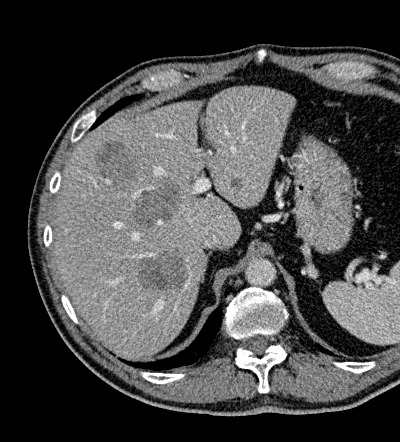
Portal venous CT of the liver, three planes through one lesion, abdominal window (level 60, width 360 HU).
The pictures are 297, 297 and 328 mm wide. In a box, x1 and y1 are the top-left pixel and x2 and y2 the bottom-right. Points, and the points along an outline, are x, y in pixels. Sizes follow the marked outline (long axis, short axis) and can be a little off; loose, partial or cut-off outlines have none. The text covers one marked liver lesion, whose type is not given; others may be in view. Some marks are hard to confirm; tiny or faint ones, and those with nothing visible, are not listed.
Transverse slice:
There is a poorly enhancing, hypoattenuating lesion mostly in the right hepatic lobe, measuring about 4.3 x 2.9 cm. It is hypoattenuating to the liver parenchyma by about 35 HU (55 versus 90 HU). Outline: 164,178 172,180 179,186 181,193 179,205 173,211 171,217 168,220 158,221 149,228 141,227 135,222 132,216 135,201 143,191 155,189 159,181.
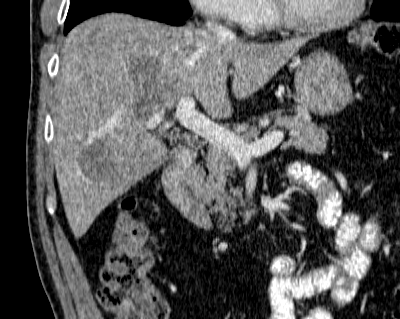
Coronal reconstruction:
4.9 x 3.8 cm overall. Its outline runs through 139,55 155,57 159,61 162,73 165,75 175,75 180,81 177,96 169,102 157,106 151,116 146,120 140,120 134,112 135,89 128,70 130,59 138,57.
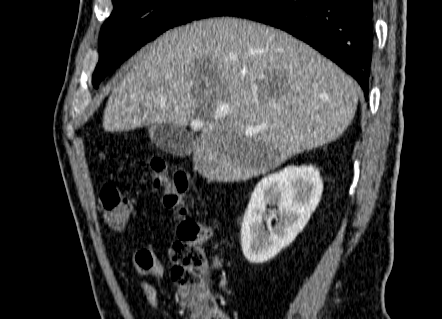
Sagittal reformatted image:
4.9 x 2.9 cm. Outline: 200,55 209,57 215,63 221,78 225,81 227,85 230,95 228,100 218,103 213,116 209,120 202,120 201,118 198,118 195,114 195,105 191,98 190,92 192,83 189,78 189,67 193,59 199,57.
IMPRESSION: The lesion is 4.0 x 4.0 x 5.0 cm in extent (transverse x anteroposterior x craniocaudal), about 24 mL.